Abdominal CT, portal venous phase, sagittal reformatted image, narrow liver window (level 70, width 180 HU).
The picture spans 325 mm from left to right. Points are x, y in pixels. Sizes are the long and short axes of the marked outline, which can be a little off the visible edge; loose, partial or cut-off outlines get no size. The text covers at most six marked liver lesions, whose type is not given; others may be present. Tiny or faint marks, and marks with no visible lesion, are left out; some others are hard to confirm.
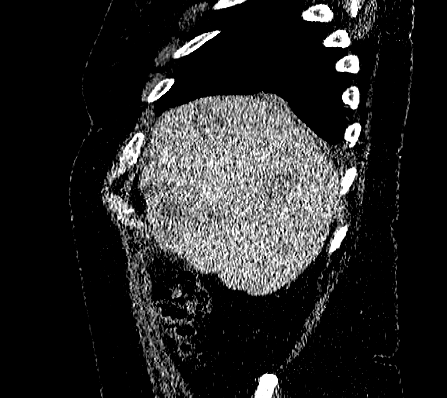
{"findings": "Three focal liver lesions are marked on this plane. (1) Hypoattenuating mass, in the right lobe, anteriorly, at (167, 207). (2) 31 by 26 mm round slightly hypoattenuating lesion in the right hepatic lobe, at (279, 186). (3) Ovoid faintly hypoattenuating mass lesion, 32 by 23 mm, in the right liver lobe, at (208, 120).", "appearance": "Lesion 1's attenuation is about 70 HU; the adjacent liver is about 90 HU.", "impression": "Three liver lesions in the right lobe on this plane. All are hypoattenuating to the liver."}